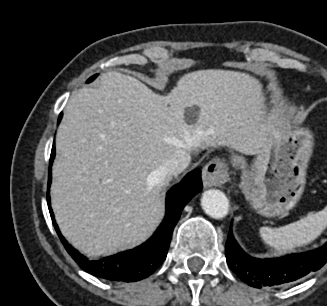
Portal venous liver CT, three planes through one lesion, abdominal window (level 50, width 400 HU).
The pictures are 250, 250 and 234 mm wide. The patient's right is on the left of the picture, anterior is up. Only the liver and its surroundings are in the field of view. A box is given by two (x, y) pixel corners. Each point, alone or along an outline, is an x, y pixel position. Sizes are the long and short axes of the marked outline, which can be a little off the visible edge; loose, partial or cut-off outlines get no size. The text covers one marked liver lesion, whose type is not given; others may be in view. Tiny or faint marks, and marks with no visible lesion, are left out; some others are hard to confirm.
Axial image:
A hypoattenuating focal lesion is seen in the left lobe; it measures about 16 x 12 mm on this slice. It is hypoattenuating to the liver parenchyma by about 100 HU (10 versus 110 HU). Its margin is well defined. Its edge follows (193, 105) (199, 108) (198, 118) (194, 123) (187, 123) (184, 119) (184, 111) (185, 108).
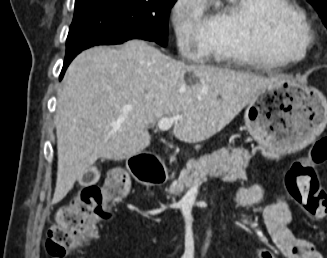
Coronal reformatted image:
13 x 12 mm. Its outline runs through (187, 71) (193, 71) (196, 73) (199, 79) (197, 83) (191, 85) (185, 83) (184, 73).
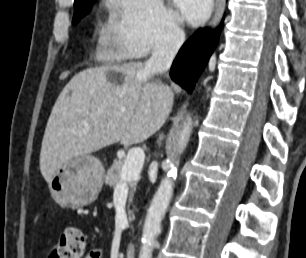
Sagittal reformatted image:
16 x 13 mm. Outline: (108, 69) (113, 69) (114, 71) (121, 72) (123, 75) (123, 83) (120, 85) (109, 83) (106, 80) (106, 72).
Conclusion: The lesion has a longest axial diameter of 16 mm over all slices, spans 13 mm from top to bottom and holds about 1.2 mL.